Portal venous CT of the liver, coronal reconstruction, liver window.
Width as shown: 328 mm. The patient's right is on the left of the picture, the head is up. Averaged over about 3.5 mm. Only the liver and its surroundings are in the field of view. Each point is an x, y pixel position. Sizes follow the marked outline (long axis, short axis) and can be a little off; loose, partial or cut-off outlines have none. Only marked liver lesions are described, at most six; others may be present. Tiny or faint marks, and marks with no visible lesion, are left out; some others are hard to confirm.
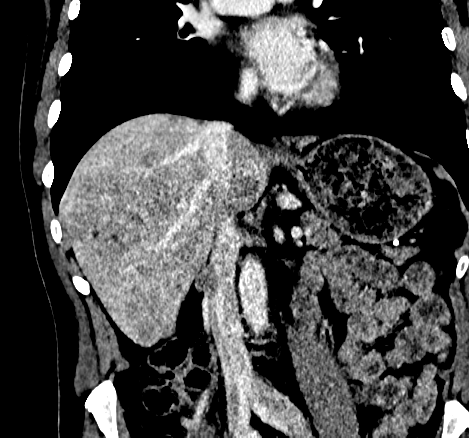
{"findings": "At least three marked liver lesions are seen on this plane. (1) Large faintly hypoattenuating mass lesion in the right liver lobe, at (113, 228). (2) Mildly hypoattenuating mass lesion mostly in the right hepatic lobe, at (141, 309). (3) Oval hypoattenuating lesion in the right lobe, at (150, 157). This plane passes near its edge.", "appearance": "Lesion 1 is hypoattenuating to the liver parenchyma by about 15 HU (85 versus 100 HU). Its outline is notched, as when neighboring lesions touch.", "impression": "Multiple liver lesions in the right lobe. All are hypoattenuating to the liver."}